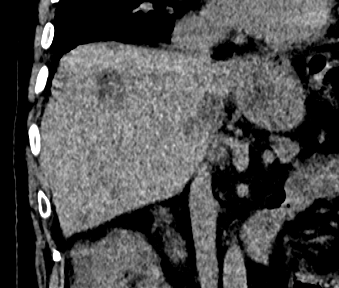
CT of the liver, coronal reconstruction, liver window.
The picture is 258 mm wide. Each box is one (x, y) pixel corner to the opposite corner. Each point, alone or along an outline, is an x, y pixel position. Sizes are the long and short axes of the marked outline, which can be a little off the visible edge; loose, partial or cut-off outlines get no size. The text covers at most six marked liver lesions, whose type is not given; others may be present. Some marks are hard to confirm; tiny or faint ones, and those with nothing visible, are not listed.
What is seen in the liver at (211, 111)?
Focal lesion in the liver, abutting the liver capsule, about 24 x 18 mm.
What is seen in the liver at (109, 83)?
Focal lesion in the right hepatic lobe, about 28 x 23 mm.